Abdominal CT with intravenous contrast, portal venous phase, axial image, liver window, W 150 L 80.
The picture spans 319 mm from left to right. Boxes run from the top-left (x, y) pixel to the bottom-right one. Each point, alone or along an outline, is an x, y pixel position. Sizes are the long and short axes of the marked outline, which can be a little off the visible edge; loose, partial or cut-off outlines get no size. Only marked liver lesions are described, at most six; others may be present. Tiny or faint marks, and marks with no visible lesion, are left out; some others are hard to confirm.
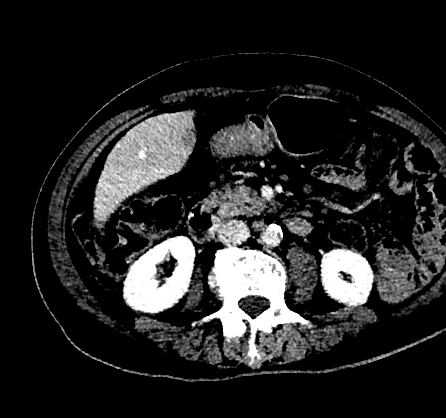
Findings: A hypoattenuating focal lesion is seen in the liver, subcapsular; it measures about 1.1 x 0.9 cm on this slice. It measures about 75 HU against about 100 HU in the liver around it. Its edge follows 187,131 191,131 193,134 193,141 189,145 185,144 182,140 182,136.
IMPRESSION: Hypoattenuating focal lesion, 1.1 cm, in the liver.